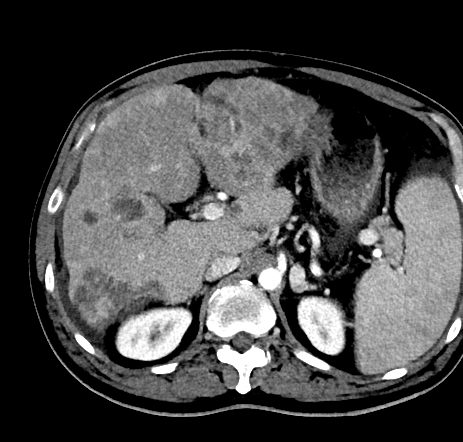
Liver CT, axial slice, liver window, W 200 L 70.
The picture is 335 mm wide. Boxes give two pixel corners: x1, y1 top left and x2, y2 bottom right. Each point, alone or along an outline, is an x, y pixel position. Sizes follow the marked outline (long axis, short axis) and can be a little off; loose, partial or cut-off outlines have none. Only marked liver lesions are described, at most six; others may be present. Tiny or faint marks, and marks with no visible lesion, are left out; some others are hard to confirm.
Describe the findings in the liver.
This slice shows at least six marked areas, which belong to at least three liver lesions. (1a) Large hypoattenuating part, in the right liver lobe, at (96, 284). This slice passes near its lower end. (2) Heterogeneous lesion in the left lobe, at (221, 125). (1b) Hypoattenuating part, in the right liver lobe, at (127, 208). This slice passes near its lower end. (1c) Lobulated hypoattenuating part, in the left lobe, at (286, 139). It is larger on the slices above. (3) Hypoattenuating focal lesion in the left liver lobe, at (242, 160). (1d) Hypoattenuating part, in the right liver lobe, at (90, 218). It is larger on the slices above.
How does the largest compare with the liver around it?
Part 1a's attenuation is about 55 HU; the adjacent liver is about 85 HU. It may consist of adjoining lesions.